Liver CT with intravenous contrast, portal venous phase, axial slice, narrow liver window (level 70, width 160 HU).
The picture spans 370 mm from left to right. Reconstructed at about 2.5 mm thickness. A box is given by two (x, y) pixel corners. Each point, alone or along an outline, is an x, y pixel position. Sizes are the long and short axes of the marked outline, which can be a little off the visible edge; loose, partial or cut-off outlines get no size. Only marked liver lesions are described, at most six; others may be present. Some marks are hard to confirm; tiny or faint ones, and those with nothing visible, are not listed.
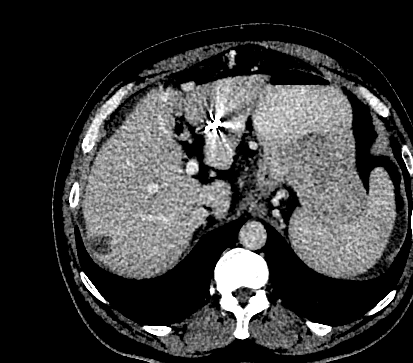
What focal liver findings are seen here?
This slice shows a round poorly enhancing, hypoattenuating focal lesion in the liver, about 22 x 19 mm.
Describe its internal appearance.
Its attenuation is about 35 HU; the adjacent liver is about 85 HU.
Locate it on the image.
Its bounding box is (89, 235)-(110, 255).